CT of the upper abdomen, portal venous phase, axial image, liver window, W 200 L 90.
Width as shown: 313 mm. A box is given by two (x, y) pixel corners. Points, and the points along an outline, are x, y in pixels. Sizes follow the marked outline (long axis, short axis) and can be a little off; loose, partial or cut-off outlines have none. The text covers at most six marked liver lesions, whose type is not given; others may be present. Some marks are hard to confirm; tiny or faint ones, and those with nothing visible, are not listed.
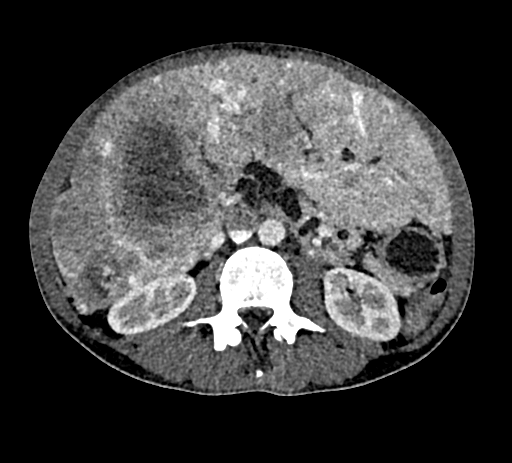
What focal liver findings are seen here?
There are at least four marked areas on this slice; they are parts of at least three liver lesions. (1a) Large lobulated hypoattenuating part mostly in the right hepatic lobe, at (158, 184). It is larger on the slices above. (1b) Hypoattenuating part in the left hepatic lobe, at (274, 127). This slice passes near its lower end. (2) Lesion, in the right hepatic lobe, at (103, 281). (3) 8 mm hypoattenuating lesion in the left lobe, outline (348, 174) (352, 174) (356, 177) (355, 183) (350, 186) (346, 185) (344, 182) (345, 177).
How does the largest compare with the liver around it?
Part 1a's attenuation is about 60 HU; the adjacent liver is about 100 HU. It enhances only in part, measuring from about 30 to 95 HU. It may consist of adjoining lesions.